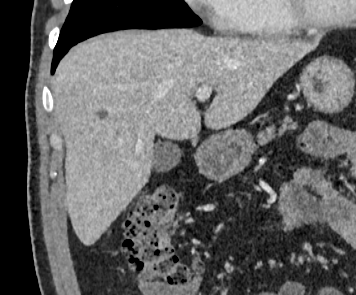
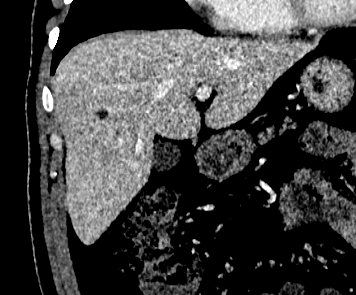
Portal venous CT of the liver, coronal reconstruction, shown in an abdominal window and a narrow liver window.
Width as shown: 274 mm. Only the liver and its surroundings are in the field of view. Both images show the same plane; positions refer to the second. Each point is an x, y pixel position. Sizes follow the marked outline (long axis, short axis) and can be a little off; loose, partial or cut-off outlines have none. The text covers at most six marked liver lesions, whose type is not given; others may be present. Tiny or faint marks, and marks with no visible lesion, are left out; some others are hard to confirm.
Findings: A hypoattenuating lesion is seen in the right liver lobe; it measures about 9 mm on this plane. At this size it is too small to characterize. It lies at (102, 113).
Impression: Hypoattenuating lesion, 9 mm, in the right liver lobe.